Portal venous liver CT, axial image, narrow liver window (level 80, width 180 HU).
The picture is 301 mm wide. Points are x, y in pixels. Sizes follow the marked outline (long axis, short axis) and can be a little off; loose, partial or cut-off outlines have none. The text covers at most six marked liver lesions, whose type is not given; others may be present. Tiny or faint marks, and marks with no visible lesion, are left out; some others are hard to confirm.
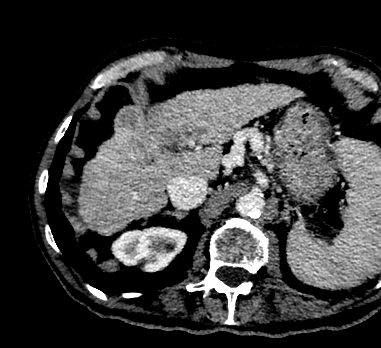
- Findings: Two focal liver lesions are marked on this slice. (1) Hypoattenuating lesion in the liver, at (171, 140). This slice passes near its upper end. (2) 17 x 15 mm rounded mildly hypoattenuating focal lesion in the right lobe, subcapsular, at (127, 117).
- Appearance: Lesion 1's attenuation is about 70 HU; the adjacent liver is about 95 HU.
- Impression: Multiple liver lesions.